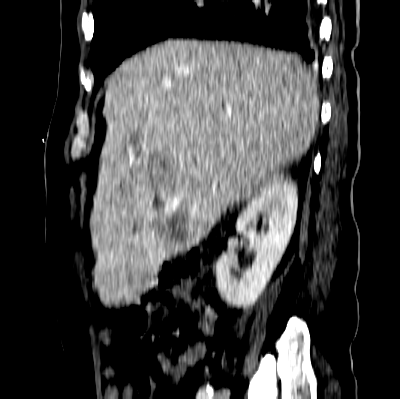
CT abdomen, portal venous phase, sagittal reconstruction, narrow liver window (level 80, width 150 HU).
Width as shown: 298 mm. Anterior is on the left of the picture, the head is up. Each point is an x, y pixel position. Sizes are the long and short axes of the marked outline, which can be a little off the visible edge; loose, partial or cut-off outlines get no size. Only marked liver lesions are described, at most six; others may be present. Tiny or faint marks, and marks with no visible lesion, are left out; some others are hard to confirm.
- Findings: Two focal liver lesions are marked on this plane. (1) Oval mildly hypoattenuating mass lesion, 32 by 22 mm, in the liver, at (160, 170). (2) 29 by 27 mm hypoattenuating lesion in the liver, at (174, 227).
- Appearance: Lesion 1 measures about 85 HU against about 100 HU in the liver around it.
- Impression: Multiple liver lesions, up to 3.2 cm here.